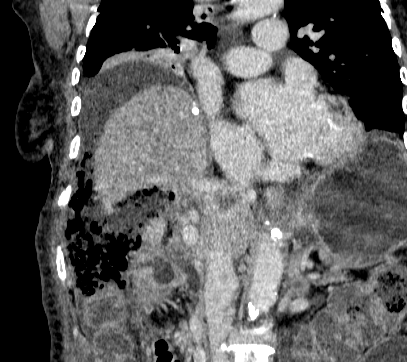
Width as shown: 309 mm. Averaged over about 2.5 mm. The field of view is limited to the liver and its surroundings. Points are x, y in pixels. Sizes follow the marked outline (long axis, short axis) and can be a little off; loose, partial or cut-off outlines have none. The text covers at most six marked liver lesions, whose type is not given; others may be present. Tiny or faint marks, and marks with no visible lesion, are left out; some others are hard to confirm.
Liver CT, coronal reconstruction, narrow liver window (level 50, width 200 HU).
Findings: Hypoattenuating lesion in the liver, about 20 by 16 mm. Its attenuation is about 45 HU; the adjacent liver is about 75 HU.
IMPRESSION: Hypoattenuating lesion, 2.0 cm, in the liver.